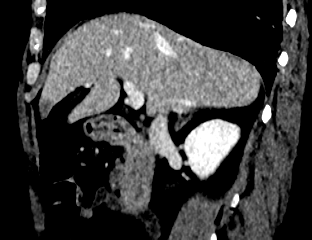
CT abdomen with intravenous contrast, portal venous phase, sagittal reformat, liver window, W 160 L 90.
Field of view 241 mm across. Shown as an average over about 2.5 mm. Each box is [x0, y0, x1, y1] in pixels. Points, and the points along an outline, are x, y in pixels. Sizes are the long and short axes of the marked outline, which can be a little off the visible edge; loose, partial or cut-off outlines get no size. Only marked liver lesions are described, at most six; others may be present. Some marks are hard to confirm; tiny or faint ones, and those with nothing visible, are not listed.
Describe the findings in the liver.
Hypoattenuating lesion in the left liver lobe.
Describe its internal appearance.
Its attenuation is about 65 HU; the adjacent liver is about 100 HU.
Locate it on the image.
Position: (43, 104).